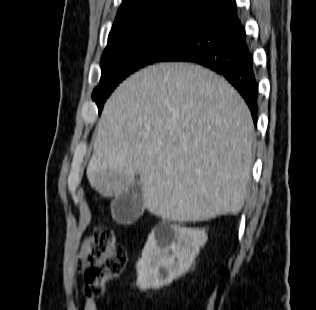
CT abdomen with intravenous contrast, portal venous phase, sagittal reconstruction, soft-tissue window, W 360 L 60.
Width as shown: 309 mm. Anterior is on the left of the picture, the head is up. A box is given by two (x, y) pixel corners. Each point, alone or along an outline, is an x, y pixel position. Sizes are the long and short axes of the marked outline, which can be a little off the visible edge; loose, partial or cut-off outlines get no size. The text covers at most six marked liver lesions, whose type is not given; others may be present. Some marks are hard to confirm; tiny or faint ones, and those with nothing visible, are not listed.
FINDINGS: At least two marked liver lesions are seen on this plane. (1) 39 by 31 mm hypoattenuating mass in the right hepatic lobe, subcapsular, outline (97, 169) (129, 169) (130, 174) (128, 178) (127, 189) (121, 189) (119, 196) (101, 196) (101, 190) (100, 189) (94, 189) (94, 175) (95, 172) (97, 171). (2) 6 by 4 mm hypoattenuating focal lesion in the right hepatic lobe, outline (173, 141) (176, 141) (176, 146) (173, 143). At this size, lesion 2 is too small to characterize. Lesion 1's attenuation is about 65 HU; the adjacent liver is about 95 HU.
Conclusion: Multiple liver lesions in the right lobe, up to 3.9 cm here.